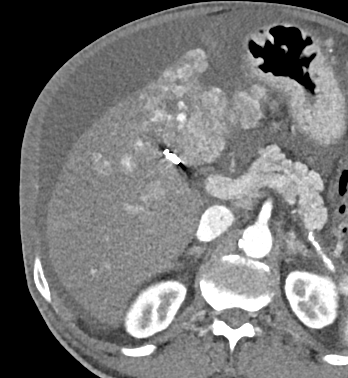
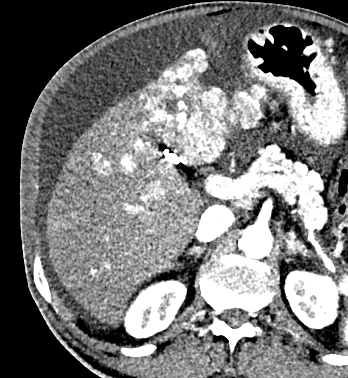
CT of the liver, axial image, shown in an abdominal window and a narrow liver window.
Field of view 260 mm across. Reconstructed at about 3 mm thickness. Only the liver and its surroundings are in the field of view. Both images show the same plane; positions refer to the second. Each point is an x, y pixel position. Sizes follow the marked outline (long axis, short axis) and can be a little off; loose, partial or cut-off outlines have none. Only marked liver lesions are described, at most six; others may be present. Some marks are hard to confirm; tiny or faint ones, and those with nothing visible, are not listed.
{"findings": "This slice shows four marked liver lesions. (1) Large hyperattenuating lesion mostly in the left hepatic lobe, at (184, 112). (2) 19 by 14 mm oval hyperattenuating lesion in the right liver lobe, at (153, 194). (3) Hyperattenuating lesion, 18 by 11 mm, in the right liver lobe, at (100, 162). (4) 15 by 11 mm hyperattenuating focal lesion in the right hepatic lobe, at (127, 163).", "appearance": "Lesion 1 is hyperattenuating to the liver parenchyma by about 50 HU (80 versus 30 HU). It is heterogeneous, ranging from about 25 to 130 HU. Its outline is notched, as when neighboring lesions touch. A markedly hyperattenuating focus of over 1000 HU lies within it.", "impression": "Four liver lesions in both lobes on this slice. All are hyperattenuating to the liver."}